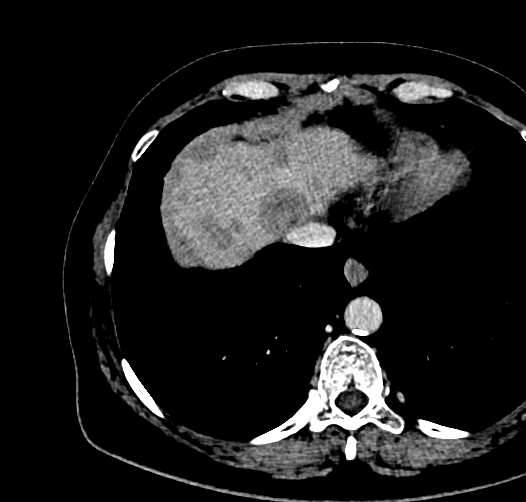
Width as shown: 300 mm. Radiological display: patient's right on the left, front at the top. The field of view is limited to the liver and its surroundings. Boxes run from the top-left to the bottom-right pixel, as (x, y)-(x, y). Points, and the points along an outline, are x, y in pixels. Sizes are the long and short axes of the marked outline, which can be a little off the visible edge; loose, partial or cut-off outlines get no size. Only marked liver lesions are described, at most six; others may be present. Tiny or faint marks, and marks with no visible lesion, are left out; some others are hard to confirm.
CT of the liver, portal venous phase, axial image, liver window.
FINDINGS: There are four marked areas on this slice; they are parts of two liver lesions. (1a) 31 x 25 mm hypoattenuating part in the liver, outline (284, 187) (293, 188) (301, 193) (308, 202) (309, 212) (305, 220) (299, 225) (282, 236) (272, 236) (267, 234) (260, 225) (259, 213) (261, 203) (272, 191). (1b) Slightly hypoattenuating part in the right lobe, at (224, 239). (2) Hypoattenuating lesion, in the liver, at (204, 150). It is larger on the slices below. (1c) Rounded hypoattenuating part, 14 x 12 mm, in the liver, outline (278, 144) (285, 144) (292, 153) (291, 162) (286, 166) (278, 165) (272, 158) (272, 150). Part 1a measures about 60 HU against about 90 HU in the liver around it.
IMPRESSION: Multiple liver lesions. All are hypoattenuating to the liver.